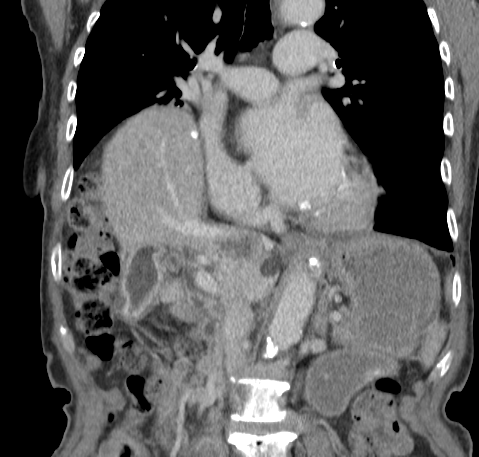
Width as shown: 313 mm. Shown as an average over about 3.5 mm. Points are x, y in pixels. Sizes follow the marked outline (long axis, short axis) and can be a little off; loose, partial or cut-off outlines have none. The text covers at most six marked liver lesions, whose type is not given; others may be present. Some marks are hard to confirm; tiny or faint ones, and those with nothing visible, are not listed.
Liver CT, portal venous phase, coronal reformatted image, soft-tissue window.
Two focal liver lesions are marked on this plane. (1) Poorly enhancing, hypoattenuating lesion, in the liver, at (238, 247). (2) Hypoattenuating lesion, 1.3 x 1.1 cm, in the liver, at (268, 268). Lesion 1 measures about 50 HU against about 100 HU in the liver around it.